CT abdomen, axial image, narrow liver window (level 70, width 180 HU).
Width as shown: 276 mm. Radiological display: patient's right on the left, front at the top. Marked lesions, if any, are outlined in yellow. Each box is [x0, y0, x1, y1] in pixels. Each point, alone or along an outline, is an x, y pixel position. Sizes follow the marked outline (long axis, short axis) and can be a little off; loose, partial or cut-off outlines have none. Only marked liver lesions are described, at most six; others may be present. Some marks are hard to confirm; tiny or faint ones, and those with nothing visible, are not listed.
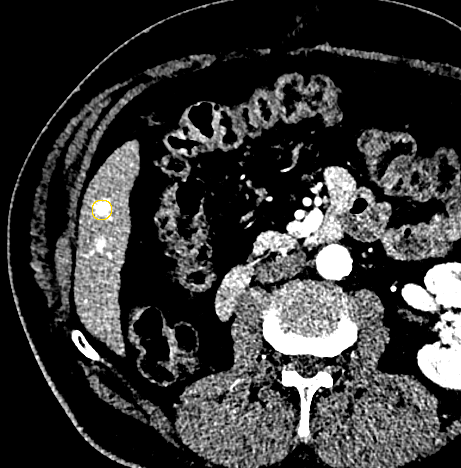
A round hyperattenuating lesion is seen in the right liver lobe; it measures about 1.2 x 1.1 cm on this slice.